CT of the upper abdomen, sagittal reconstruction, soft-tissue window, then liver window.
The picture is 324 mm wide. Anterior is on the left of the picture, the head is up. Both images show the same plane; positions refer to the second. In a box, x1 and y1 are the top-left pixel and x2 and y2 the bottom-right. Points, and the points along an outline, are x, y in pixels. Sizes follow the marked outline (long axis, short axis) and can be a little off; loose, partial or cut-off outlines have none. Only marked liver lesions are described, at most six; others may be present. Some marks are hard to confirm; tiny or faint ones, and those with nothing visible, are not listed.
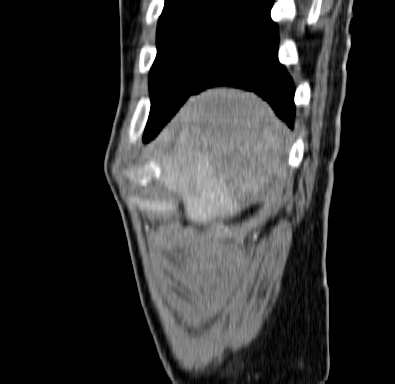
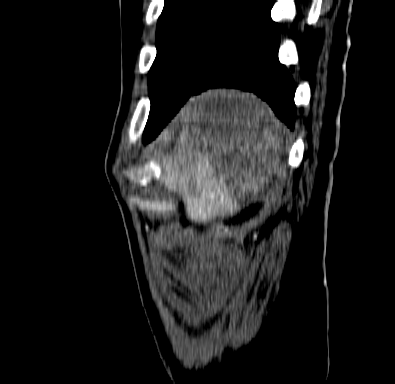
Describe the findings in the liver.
A large hypoattenuating lesion is seen in the right hepatic lobe.
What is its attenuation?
It measures about 60 HU against about 85 HU in the liver around it. Its outline is notched, as when neighboring lesions touch.
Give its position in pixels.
Position: (228, 133).